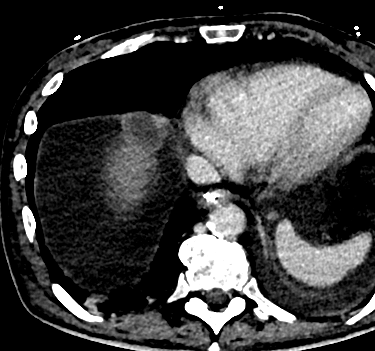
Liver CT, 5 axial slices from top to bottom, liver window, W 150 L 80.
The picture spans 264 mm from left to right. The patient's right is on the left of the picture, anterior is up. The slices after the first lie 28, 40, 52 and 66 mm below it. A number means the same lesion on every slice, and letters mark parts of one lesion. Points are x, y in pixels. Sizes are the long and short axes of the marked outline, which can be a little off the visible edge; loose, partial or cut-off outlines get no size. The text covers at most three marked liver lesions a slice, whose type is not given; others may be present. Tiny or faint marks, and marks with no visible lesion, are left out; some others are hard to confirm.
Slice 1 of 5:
(1) There is a mass lesion in the liver, abutting the liver capsule, measuring about 30 x 23 mm.
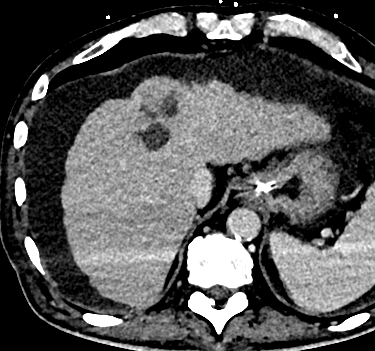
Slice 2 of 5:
(1) This slice shows a hypoattenuating mass in the liver. Its attenuation is about 50 HU; the adjacent liver is about 95 HU. Its attenuation is heterogeneous, from about 30 to 85 HU. Position: (153, 135).
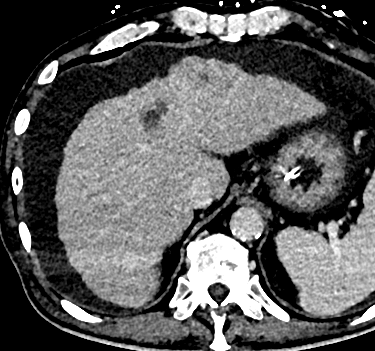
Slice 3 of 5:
This slice shows at least two marked liver lesions. (1) Ovoid hypoattenuating lesion, in the liver, at (151, 118). This slice passes near its lower end. (2) 7 x 5 mm hypoattenuating focal lesion in the left hepatic lobe, at (203, 76). At this size, lesion 2 is too small to characterize. Lesion 1 is hypoattenuating to the liver parenchyma by about 45 HU (55 versus 100 HU).
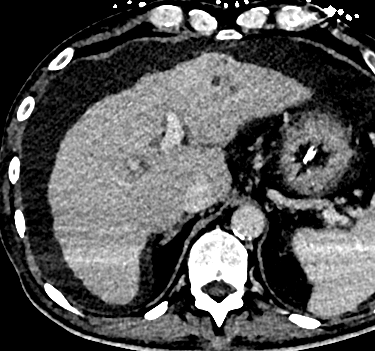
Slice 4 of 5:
Two marked liver lesions are seen on this slice. (3) 7 mm hypoattenuating lesion in the left liver lobe, at (216, 80). (4) Hypoattenuating focal lesion, 5 mm, in the left liver lobe, at (233, 89). At this size, both are too small to characterize.
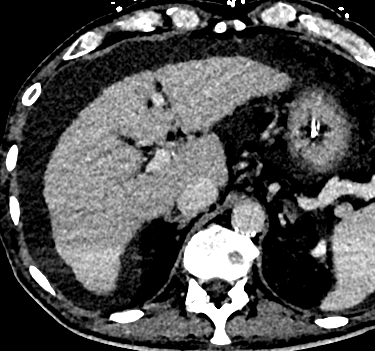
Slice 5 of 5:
No liver lesion is outlined on this slice. Liver attenuation is about 95 HU.
Conclusion: These slices show four marked liver lesions.